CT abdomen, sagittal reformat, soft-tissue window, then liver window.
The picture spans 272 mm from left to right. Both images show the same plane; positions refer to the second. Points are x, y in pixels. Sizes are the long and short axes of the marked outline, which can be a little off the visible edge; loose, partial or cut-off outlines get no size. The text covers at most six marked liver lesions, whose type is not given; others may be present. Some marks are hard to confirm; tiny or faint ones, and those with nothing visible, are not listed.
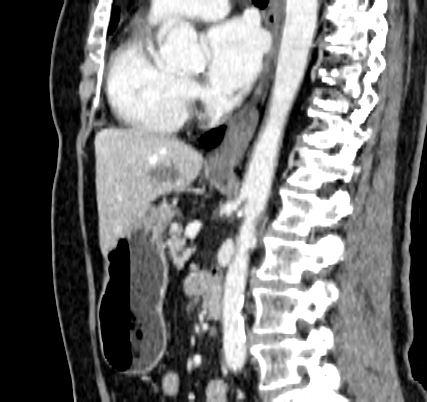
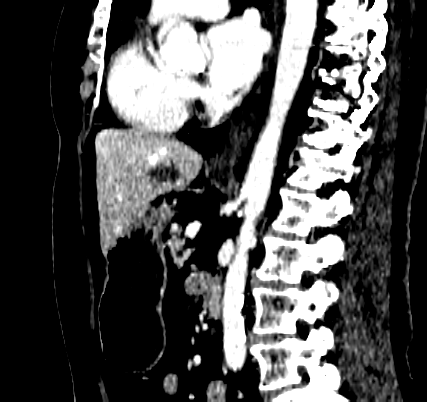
Hypoattenuating focal lesion in the left hepatic lobe, about 18 by 14 mm. It measures about 60 HU against about 130 HU in the liver around it. It is well defined.